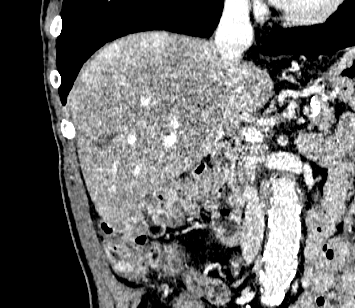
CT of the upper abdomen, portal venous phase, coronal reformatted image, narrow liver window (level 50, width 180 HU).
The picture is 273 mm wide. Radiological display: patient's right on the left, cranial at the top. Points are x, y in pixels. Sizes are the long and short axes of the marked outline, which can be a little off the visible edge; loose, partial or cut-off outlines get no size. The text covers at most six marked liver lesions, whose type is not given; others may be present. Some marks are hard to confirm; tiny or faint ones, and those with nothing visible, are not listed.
FINDINGS: Hypoattenuating focal lesion in the right hepatic lobe. It measures about 40 HU against about 70 HU in the liver around it. Position: (104, 141).
IMPRESSION: Hypoattenuating focal lesion in the right hepatic lobe on this plane.